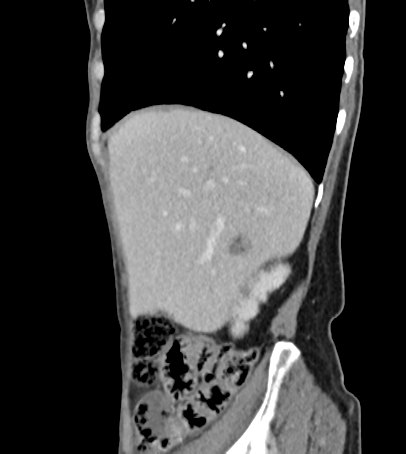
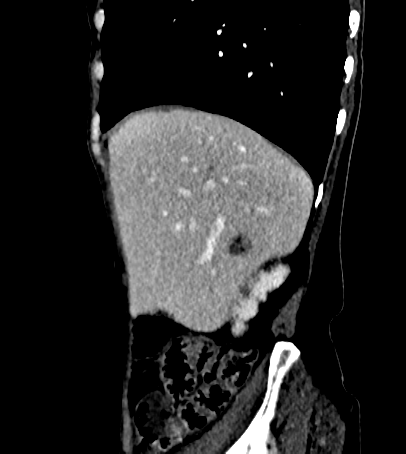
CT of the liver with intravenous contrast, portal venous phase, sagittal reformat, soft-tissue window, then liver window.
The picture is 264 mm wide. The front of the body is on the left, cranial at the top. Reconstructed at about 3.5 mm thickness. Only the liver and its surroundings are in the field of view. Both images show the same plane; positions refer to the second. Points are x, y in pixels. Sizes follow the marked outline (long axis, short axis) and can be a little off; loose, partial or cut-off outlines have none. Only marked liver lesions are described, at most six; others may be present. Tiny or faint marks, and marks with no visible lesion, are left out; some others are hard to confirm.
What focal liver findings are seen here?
This plane shows a poorly enhancing, hypoattenuating lesion in the right lobe. Only its margin lies in this plane.
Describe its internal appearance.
It measures about 50 HU against about 105 HU in the liver around it. It is well circumscribed.
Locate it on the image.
Position: (238, 245).